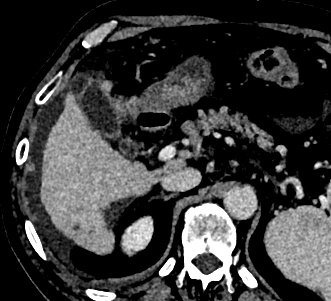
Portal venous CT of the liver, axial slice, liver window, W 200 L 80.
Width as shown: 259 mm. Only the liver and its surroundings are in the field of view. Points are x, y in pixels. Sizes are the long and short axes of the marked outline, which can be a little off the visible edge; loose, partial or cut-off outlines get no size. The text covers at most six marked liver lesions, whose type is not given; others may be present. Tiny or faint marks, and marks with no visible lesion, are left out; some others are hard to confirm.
On this image: A hypoattenuating focal lesion is seen in the right liver lobe, posteriorly; it measures about 6 mm on this slice. At this size it is too small to characterize. Position: (76, 227).
IMPRESSION: Hypoattenuating focal lesion in the right liver lobe, 6 mm on this slice.